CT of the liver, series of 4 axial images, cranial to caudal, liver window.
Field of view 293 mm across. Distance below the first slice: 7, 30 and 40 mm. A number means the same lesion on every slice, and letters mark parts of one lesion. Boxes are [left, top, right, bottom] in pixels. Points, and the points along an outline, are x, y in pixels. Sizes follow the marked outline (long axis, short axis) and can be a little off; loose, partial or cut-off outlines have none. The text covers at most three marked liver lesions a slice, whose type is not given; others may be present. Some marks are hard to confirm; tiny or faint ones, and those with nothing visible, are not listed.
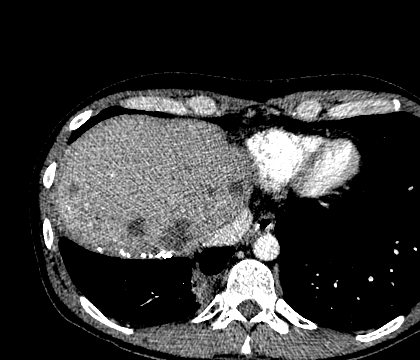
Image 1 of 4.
At least five marked liver lesions are seen on this slice. (1) Hypoattenuating lesion, 2.6 x 1.9 cm, in the right liver lobe, toward the back, within [159, 219, 191, 251]. (2) Round hypoattenuating lesion, in the right hepatic lobe, toward the back, at (136, 227). This slice passes near its upper end. (3) 1.1 x 1.1 cm rounded hypoattenuating lesion in the liver, within [229, 181, 243, 195]. Lesion 1 measures about 40 HU against about 80 HU in the liver around it.
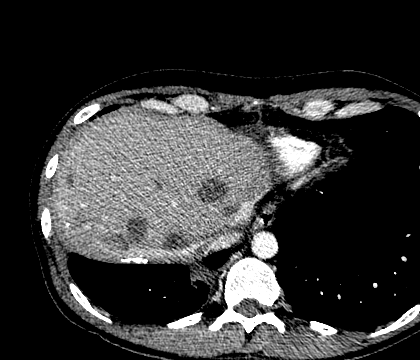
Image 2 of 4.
This slice shows five marked liver lesions. (4) Lobulated hypoattenuating lesion in the liver, 3.3 x 2.0 cm overall, outline 209,179 218,179 224,182 227,186 228,193 224,201 234,202 238,205 238,210 232,218 227,218 222,214 221,211 224,204 223,202 207,202 200,197 199,189 202,183. (2) Lobulated hypoattenuating mass in the right hepatic lobe, toward the back, 3.2 x 1.7 cm overall, outline 134,217 141,217 146,221 146,235 141,240 130,241 125,249 113,246 105,240 115,235 124,236 126,234 128,221. (1) 1.9 x 1.3 cm ovoid hypoattenuating focal lesion in the right hepatic lobe, posteriorly, within [163, 232, 189, 250]. Lesion 4 measures about 40 HU against about 85 HU in the liver around it. It may consist of adjoining lesions.
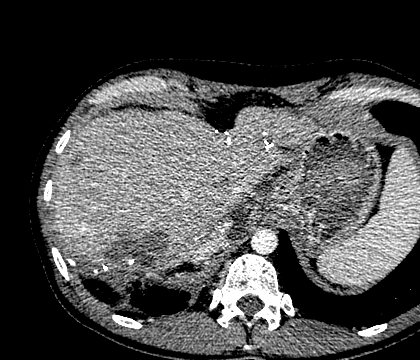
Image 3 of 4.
This slice shows at least two marked liver lesions. (2) 4.7 x 2.5 cm hypoattenuating mass lesion in the right liver lobe, toward the back, within [105, 231, 168, 268]. (5) Hypoattenuating lesion in the right hepatic lobe, at (75, 161). This slice passes near its upper end. Lesion 2 is hypoattenuating to the liver parenchyma by about 40 HU (45 versus 85 HU).
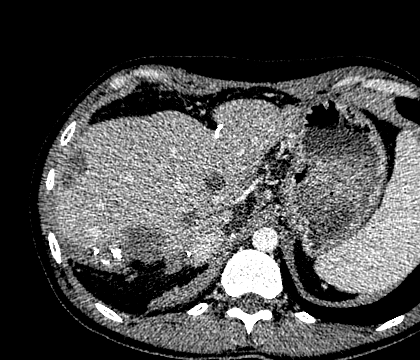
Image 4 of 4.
Four focal liver lesions are marked on this slice. (2) Hypoattenuating lesion in the right hepatic lobe, posteriorly, at (137, 243). (5) Oval hypoattenuating lesion, 2.8 x 1.6 cm, in the right liver lobe, within [60, 149, 86, 186]. (6) Rounded hypoattenuating lesion, 1.4 x 1.4 cm, in the liver, within [205, 173, 224, 192]. Lesion 2's attenuation is about 50 HU; the adjacent liver is about 90 HU.
Summary: The scan holds more than 15 marked liver lesions.